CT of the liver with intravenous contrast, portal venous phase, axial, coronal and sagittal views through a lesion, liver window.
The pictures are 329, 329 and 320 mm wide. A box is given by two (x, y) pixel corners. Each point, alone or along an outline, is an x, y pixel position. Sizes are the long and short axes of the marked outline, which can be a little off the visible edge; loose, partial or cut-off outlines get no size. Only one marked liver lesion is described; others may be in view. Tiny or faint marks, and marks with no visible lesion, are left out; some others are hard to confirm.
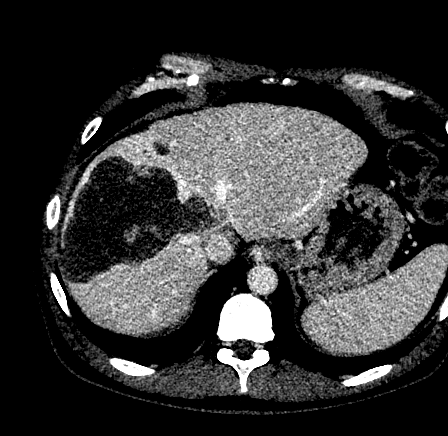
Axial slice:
This slice shows an oval hypoattenuating, poorly enhancing lesion in the liver, about 12 x 9 mm. It is hypoattenuating to the liver parenchyma by about 75 HU (45 versus 120 HU). It is well circumscribed. Its edge follows (156, 142) (165, 144) (168, 149) (167, 152) (164, 154) (158, 153) (154, 147) (154, 144).
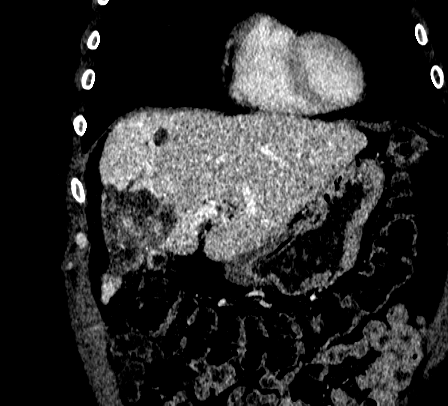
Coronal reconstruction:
13 x 10 mm. Its outline runs through (159, 129) (164, 129) (167, 133) (167, 139) (162, 145) (156, 145) (154, 142) (155, 132).
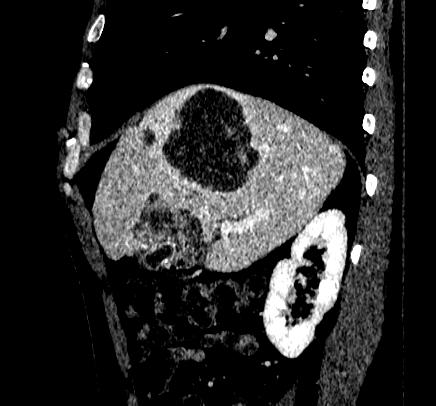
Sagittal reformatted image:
13 x 10 mm. Outline: (145, 129) (149, 129) (153, 133) (154, 138) (151, 145) (146, 145) (143, 142) (142, 136).
Conclusion: The lesion has a longest axial diameter of 12 mm over all slices, spans 12 mm from top to bottom and holds about 0.66 mL.